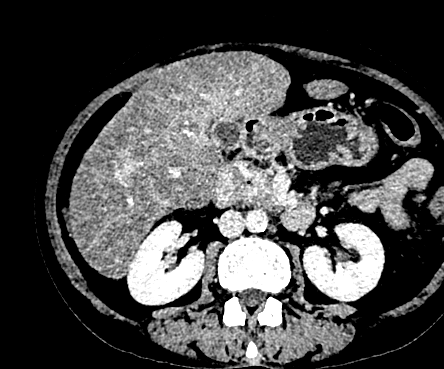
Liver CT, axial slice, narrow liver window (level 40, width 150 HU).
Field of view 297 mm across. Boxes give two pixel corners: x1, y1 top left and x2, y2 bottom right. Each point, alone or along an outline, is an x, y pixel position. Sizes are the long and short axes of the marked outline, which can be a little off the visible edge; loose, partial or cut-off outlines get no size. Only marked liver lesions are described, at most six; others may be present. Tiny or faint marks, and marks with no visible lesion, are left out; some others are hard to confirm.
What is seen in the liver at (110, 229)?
Large lobulated slightly hypoattenuating lesion mainly in the right lobe, abutting the liver capsule. It measures about 45 HU against about 55 HU in the liver around it. Its outline is notched, as when neighboring lesions touch.
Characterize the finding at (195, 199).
Mildly hypoattenuating focal lesion in the liver. Its attenuation is about 35 HU; the adjacent liver is about 50 HU.